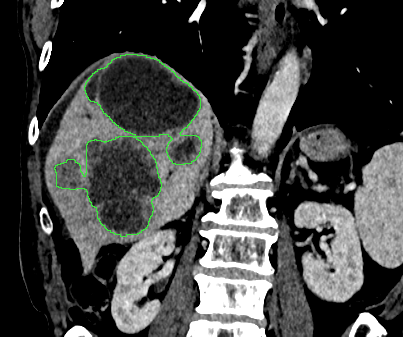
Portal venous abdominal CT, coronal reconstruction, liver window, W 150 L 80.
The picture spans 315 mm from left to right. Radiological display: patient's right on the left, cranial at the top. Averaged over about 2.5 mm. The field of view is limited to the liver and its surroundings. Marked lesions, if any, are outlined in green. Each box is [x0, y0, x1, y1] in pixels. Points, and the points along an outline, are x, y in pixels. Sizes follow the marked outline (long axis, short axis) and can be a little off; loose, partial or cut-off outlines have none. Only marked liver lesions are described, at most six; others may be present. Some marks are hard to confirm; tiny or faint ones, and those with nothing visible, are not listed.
- Findings: This plane shows two marked areas that join into one lesion outside it. (1a) Lobulated hypoattenuating part, 104 x 59 mm overall, in the right hepatic lobe, at (143, 97). (1b) Lobulated poorly enhancing, hypoattenuating part in the right liver lobe, 85 x 67 mm overall, at (121, 180).
- Appearance: Part 1a is hypoattenuating to the liver parenchyma by about 60 HU (25 versus 85 HU). It could be a cluster of lesions or two adjacent lesions that have merged.